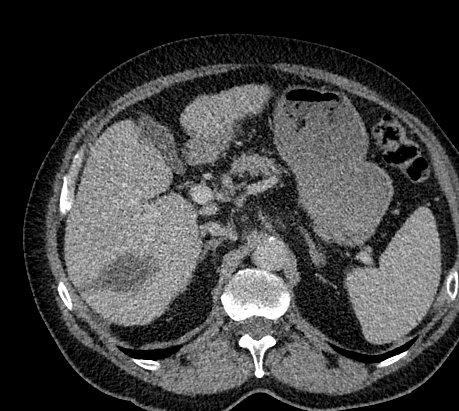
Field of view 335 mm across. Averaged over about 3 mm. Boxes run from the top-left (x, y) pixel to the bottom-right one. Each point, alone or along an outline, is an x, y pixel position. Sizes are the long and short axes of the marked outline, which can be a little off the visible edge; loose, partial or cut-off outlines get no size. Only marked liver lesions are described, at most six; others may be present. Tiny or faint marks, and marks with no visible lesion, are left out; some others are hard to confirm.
Abdominal CT, transverse slice, soft-tissue window.
An oval hypoattenuating lesion is seen in the right lobe, toward the back; it measures about 47 x 29 mm on this slice. It is hypoattenuating to the liver parenchyma by about 60 HU (25 versus 85 HU). Its outline runs through 127,252 151,256 157,263 157,271 138,290 135,291 114,291 109,288 99,286 97,280 102,269 114,260 118,255.